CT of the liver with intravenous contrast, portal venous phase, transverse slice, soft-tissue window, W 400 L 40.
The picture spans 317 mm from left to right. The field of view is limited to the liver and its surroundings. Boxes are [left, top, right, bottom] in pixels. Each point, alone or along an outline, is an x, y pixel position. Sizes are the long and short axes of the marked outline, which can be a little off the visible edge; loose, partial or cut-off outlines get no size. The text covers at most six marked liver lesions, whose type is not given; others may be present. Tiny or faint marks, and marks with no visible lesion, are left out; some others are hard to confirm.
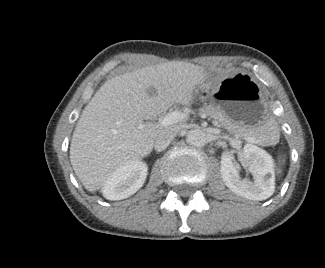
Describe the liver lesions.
This slice shows a hypoattenuating, poorly enhancing lesion in the liver, about 13 by 11 mm.
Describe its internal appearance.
It measures about 55 HU against about 100 HU in the liver around it.
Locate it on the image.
Its outline runs through 149,86 153,86 157,90 157,94 155,96 149,96 146,93 146,88.